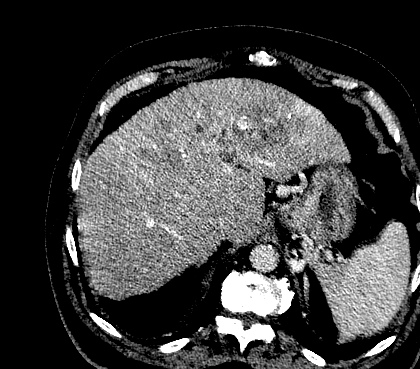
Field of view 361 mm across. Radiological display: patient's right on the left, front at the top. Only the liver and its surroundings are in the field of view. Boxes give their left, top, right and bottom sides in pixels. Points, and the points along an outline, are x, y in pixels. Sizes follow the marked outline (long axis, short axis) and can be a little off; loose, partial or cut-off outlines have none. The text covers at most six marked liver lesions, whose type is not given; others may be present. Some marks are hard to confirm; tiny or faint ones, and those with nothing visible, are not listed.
Liver CT, portal venous phase, transverse slice, liver window.
{"findings": "At least three marked liver lesions are seen on this slice. (1) Faintly hypoattenuating lesion, 53 x 45 mm, in the left hepatic lobe, within left=233, top=99, right=293, bottom=153. (2) Hypoattenuating focal lesion in the liver, at (165, 125). (3) 6 mm hypoattenuating lesion in the left lobe, within left=196, top=125, right=202, bottom=132. At this size, lesion 3 is too small to characterize.", "appearance": "Lesion 1 is hypoattenuating to the liver parenchyma by about 15 HU (70 versus 85 HU).", "impression": "Multiple liver lesions, up to 5.3 cm here. All are hypoattenuating to the liver."}